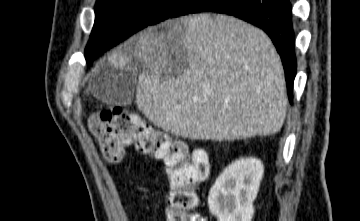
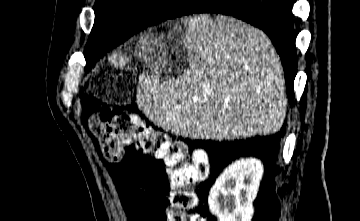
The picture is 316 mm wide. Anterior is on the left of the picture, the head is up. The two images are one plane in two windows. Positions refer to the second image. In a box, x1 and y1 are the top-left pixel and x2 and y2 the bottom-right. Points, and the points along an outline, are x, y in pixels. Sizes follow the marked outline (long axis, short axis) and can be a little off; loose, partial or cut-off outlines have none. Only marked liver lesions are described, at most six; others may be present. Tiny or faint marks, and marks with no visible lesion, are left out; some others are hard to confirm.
CT of the liver, portal venous phase, sagittal reformat, shown in an abdominal window and a narrow liver window.
FINDINGS: A poorly enhancing, hypoattenuating mass lesion is seen in the right liver lobe, subcapsular; it measures about 6.3 x 5.2 cm on this plane. It measures about 55 HU against about 90 HU in the liver around it. Outline: 173,19 180,19 186,27 184,43 191,56 188,69 179,76 160,76 159,74 147,73 137,63 123,55 122,46 131,41 141,41 147,33 159,31 165,23.
Impression: Poorly enhancing, hypoattenuating mass lesion in the right liver lobe, up to 6.3 cm here.